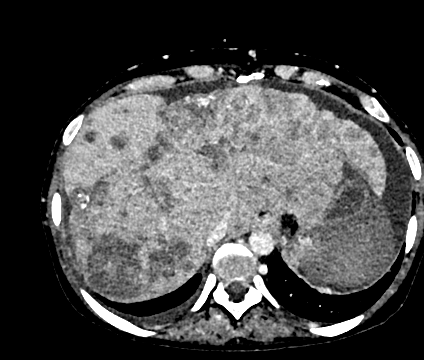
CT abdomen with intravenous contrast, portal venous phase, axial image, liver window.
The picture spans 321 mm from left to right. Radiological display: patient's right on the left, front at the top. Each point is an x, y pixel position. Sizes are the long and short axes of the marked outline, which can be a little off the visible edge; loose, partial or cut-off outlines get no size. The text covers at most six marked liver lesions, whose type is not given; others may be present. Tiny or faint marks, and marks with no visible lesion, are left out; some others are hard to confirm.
On this image: There are at least nine marked areas on this slice; they are parts of at least five liver lesions. (1a) Large part with heterogeneous enhancement mostly in the left hepatic lobe, at (275, 156). (1b) Hypoattenuating part, 8.5 x 5.0 cm, in the right hepatic lobe, at (124, 269). (1c) 3.4 x 2.1 cm hypoattenuating part in the right liver lobe, at (81, 196). (1d) Hypoattenuating part mostly in the right hepatic lobe, at (157, 190). (2) Hypoattenuating focal lesion in the left hepatic lobe, at (353, 134). (3) Poorly enhancing, hypoattenuating focal lesion in the right hepatic lobe, at (118, 142). This slice passes near its lower end. Part 1a's values run from about 50 to 110 HU. It may consist of adjoining lesions.
IMPRESSION: Multiple liver lesions in both lobes.